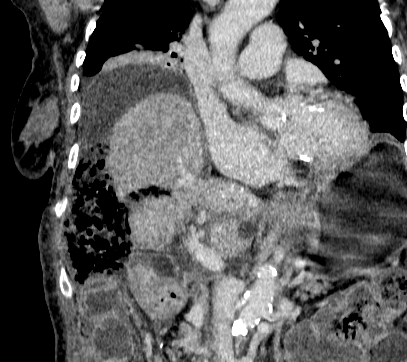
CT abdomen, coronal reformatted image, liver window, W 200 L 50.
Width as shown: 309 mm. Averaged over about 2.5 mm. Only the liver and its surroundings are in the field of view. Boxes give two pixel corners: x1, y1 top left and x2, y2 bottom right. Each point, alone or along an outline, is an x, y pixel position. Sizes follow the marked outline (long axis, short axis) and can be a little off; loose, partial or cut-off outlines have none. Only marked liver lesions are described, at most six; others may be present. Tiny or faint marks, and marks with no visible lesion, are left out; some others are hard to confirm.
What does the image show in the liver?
A hypoattenuating focal lesion is seen in the liver; it measures about 15 by 14 mm on this plane.
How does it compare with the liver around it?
It measures about 10 HU against about 60 HU in the liver around it.
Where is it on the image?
Its outline runs through 245,221 251,222 255,228 253,235 249,239 243,239 242,237 238,236 238,226.